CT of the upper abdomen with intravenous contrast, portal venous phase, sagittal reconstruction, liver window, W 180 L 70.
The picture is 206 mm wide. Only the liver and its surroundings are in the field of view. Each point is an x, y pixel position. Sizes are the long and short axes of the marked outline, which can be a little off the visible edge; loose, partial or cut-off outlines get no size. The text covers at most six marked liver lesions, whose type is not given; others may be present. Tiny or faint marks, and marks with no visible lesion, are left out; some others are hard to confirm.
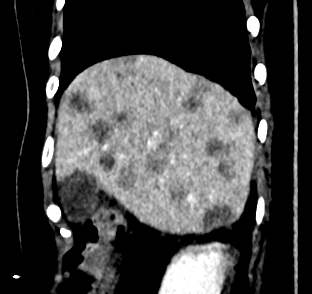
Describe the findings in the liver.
There are at least 11 marked areas on this plane; they are parts of at least five liver lesions. (1a) Ovoid hypoattenuating part, 31 x 18 mm, in the right liver lobe, toward the back, at (218, 150). (1b) Hypoattenuating part, in the right hepatic lobe, at (196, 102). (2a) Hypoattenuating part, in the right hepatic lobe, at (157, 163). (2b) Ovoid hypoattenuating part, 25 x 16 mm, in the right liver lobe, posteriorly, at (220, 215). (3) 20 x 16 mm hypoattenuating, poorly enhancing lesion in the right liver lobe, anteriorly, at (78, 102). (4a) 17 x 15 mm hypoattenuating, poorly enhancing part in the right liver lobe, toward the front, at (100, 131).
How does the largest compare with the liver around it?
Part 1a is hypoattenuating to the liver parenchyma by about 35 HU (65 versus 100 HU). It enhances unevenly, from about 40 to 95 HU.